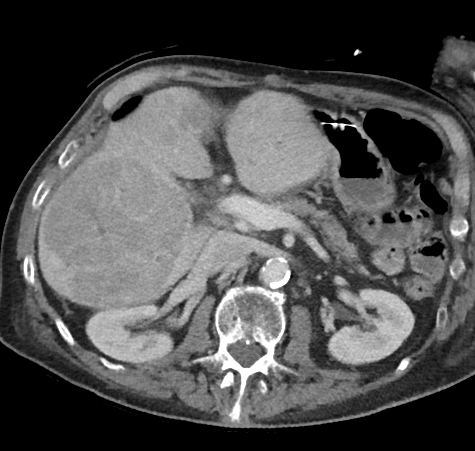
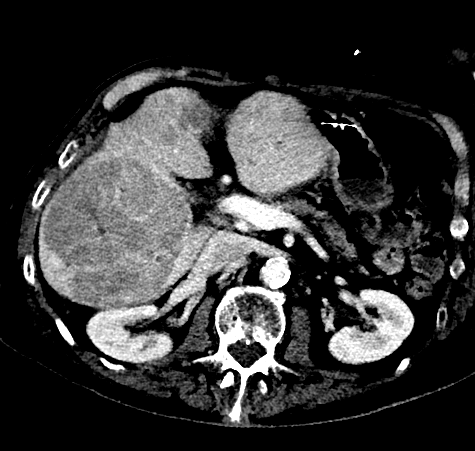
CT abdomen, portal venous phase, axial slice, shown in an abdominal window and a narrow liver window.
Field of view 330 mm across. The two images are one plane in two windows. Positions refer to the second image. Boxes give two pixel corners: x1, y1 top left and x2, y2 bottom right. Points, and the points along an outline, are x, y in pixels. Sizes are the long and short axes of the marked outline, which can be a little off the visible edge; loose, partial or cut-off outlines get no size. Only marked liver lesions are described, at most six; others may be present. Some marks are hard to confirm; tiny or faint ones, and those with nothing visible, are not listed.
Two marked liver lesions are seen on this slice. (1) Rounded hypoattenuating mass lesion, 104 x 100 mm, mostly in the right hepatic lobe, outline 111,157 137,161 153,174 167,192 177,198 184,221 179,240 181,260 175,272 159,281 153,289 132,292 108,300 82,300 74,293 73,270 47,246 43,239 44,220 52,202 81,169. (2) Hypoattenuating mass, mostly in the left hepatic lobe, at (192, 119). Lesion 1's attenuation is about 85 HU; the adjacent liver is about 105 HU.